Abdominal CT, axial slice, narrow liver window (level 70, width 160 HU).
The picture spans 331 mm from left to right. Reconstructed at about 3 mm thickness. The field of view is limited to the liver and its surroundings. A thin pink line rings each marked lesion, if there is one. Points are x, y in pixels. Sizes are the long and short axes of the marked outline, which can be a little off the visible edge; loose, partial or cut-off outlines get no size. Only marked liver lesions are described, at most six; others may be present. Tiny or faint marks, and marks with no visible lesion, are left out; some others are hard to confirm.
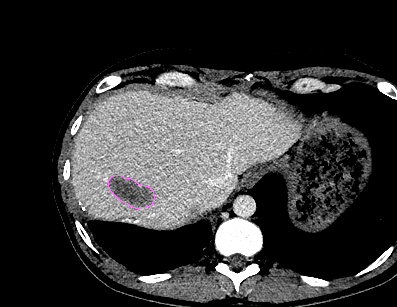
A hypoattenuating lesion is seen in the right hepatic lobe, toward the back; it measures about 4.0 x 2.0 cm on this slice. It is hypoattenuating to the liver parenchyma by about 45 HU (50 versus 95 HU).